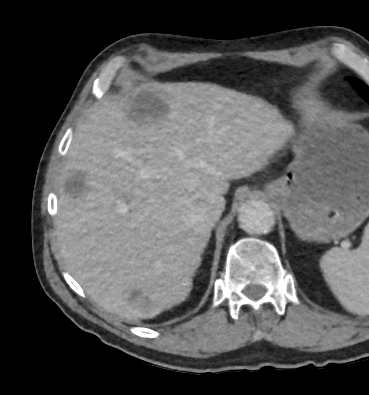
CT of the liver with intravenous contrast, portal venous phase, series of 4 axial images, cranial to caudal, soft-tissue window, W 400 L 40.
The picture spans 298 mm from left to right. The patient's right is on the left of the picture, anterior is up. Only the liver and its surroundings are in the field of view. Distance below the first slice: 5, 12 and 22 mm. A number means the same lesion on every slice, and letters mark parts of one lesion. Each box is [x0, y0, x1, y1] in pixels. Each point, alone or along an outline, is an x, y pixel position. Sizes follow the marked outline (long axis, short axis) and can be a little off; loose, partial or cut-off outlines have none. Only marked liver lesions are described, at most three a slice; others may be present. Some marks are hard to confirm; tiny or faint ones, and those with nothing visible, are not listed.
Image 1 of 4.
Three focal liver lesions are marked on this slice. (1) 3.8 x 3.0 cm hypoattenuating lesion in the liver, within [123, 88, 169, 125]. (2) 2.4 x 2.2 cm round hypoattenuating lesion in the right hepatic lobe, within [63, 171, 89, 199]. (3) 2.8 x 1.4 cm hypoattenuating, poorly enhancing lesion in the right lobe, posteriorly, within [125, 287, 153, 312]. Lesion 1 measures about 25 HU against about 80 HU in the liver around it.
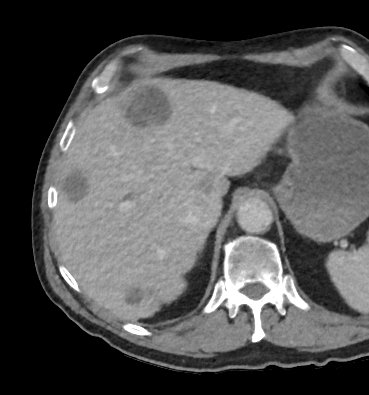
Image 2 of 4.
Three marked liver lesions are seen on this slice. (1) 4.4 x 3.7 cm rounded hypoattenuating lesion in the liver, within [118, 84, 171, 128]. (2) Round hypoattenuating focal lesion, 2.6 x 2.3 cm, in the right hepatic lobe, within [61, 170, 89, 201]. (3) 1.8 x 1.6 cm hypoattenuating focal lesion in the right lobe, posteriorly, within [125, 286, 144, 305]. Lesion 1 measures about 20 HU against about 80 HU in the liver around it.
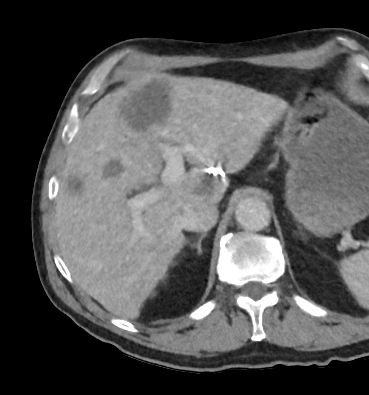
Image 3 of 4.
Three focal liver lesions are marked on this slice. (1) Hypoattenuating lesion, 4.8 x 4.0 cm, in the liver, within [118, 79, 171, 131]. (2) 1.9 x 1.8 cm rounded poorly enhancing, hypoattenuating lesion in the right hepatic lobe, within [65, 174, 84, 195]. (4) Hypoattenuating lesion, 1.9 x 1.5 cm, in the right hepatic lobe, within [103, 160, 123, 178]. Lesion 1 measures about 20 HU against about 80 HU in the liver around it.
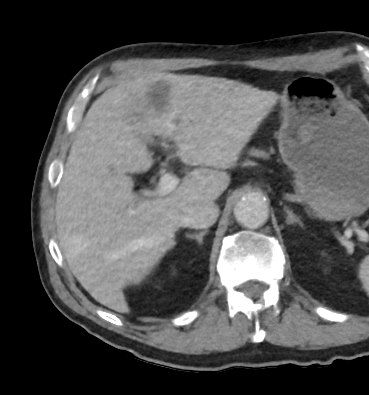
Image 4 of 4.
Two focal liver lesions are marked on this slice. (1) 4.5 x 2.4 cm hypoattenuating lesion in the liver, within [127, 80, 170, 123]. (4) Hypoattenuating lesion, in the right hepatic lobe, at (112, 169). This slice passes near its lower end. Lesion 1's attenuation is about 40 HU; the adjacent liver is about 85 HU. It is partially enhancing, ranging from about 15 to 70 HU.
Impression: Four marked liver lesions are seen on these slices. The largest has a longest axial diameter of 48 mm over all slices, spans 35 mm from top to bottom and holds about 32 mL.